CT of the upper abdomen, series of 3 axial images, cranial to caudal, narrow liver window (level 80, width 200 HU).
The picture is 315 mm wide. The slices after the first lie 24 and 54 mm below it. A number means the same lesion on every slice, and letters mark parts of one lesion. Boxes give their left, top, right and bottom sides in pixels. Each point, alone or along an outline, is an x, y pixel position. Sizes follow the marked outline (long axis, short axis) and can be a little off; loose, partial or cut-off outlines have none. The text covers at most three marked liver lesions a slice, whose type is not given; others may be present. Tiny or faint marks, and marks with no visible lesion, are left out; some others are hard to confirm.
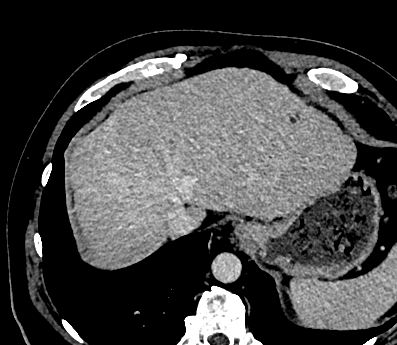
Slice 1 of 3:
(1) This slice shows a hypoattenuating focal lesion in the left liver lobe, about 0.9 x 0.6 cm. It lies within left=290, top=113, right=299, bottom=122.
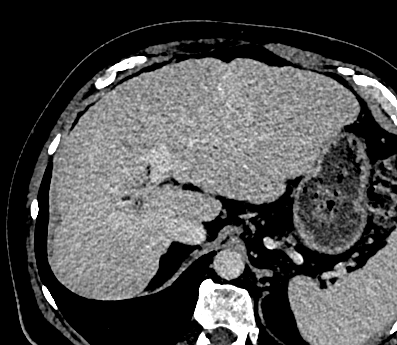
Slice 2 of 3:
No focal liver lesion is marked on this slice. Liver attenuation is about 100 HU.
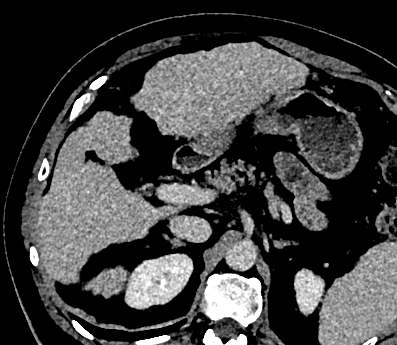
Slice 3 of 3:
No marked lesion here. The liver measures about 95 HU.
Summary: One liver lesion is marked in the scan in the left lobe. It is 0.8 x 0.9 x 0.6 cm in extent (transverse x anteroposterior x craniocaudal), about 0.19 mL.